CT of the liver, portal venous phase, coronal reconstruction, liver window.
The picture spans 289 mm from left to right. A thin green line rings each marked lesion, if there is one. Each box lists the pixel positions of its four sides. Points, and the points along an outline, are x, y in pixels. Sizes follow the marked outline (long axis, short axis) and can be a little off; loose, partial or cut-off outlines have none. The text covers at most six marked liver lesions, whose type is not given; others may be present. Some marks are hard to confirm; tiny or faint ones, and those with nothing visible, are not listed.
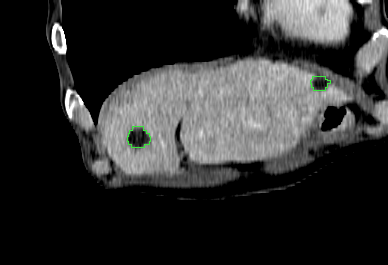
{"findings": "Two focal liver lesions are marked on this plane. (1) 1.6 x 1.4 cm rounded hypoattenuating focal lesion in the liver, at (137, 137). (2) 1.2 x 1.0 cm hypoattenuating lesion in the left liver lobe, at (319, 83).", "appearance": "Lesion 1's attenuation is about 10 HU; the adjacent liver is about 115 HU. It is well circumscribed.", "impression": "Two liver lesions, the largest 1.6 cm on this plane."}